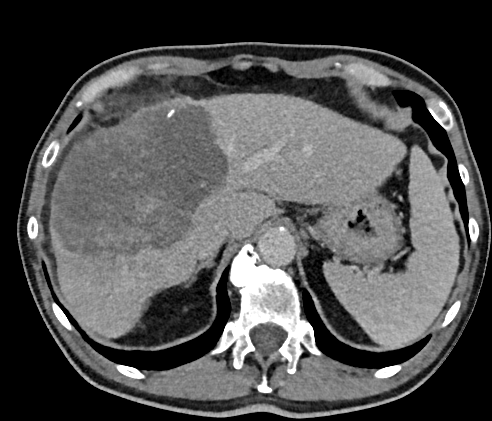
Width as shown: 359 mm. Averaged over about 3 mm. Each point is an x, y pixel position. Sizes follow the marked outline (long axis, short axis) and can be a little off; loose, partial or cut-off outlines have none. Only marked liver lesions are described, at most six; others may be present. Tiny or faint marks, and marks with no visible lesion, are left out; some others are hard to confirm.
Abdominal CT with intravenous contrast, portal venous phase, axial slice, soft-tissue window, W 360 L 60.
On this image: There is a poorly enhancing, hypoattenuating lesion mostly in the right hepatic lobe, measuring about 144 x 101 mm. Its attenuation is about 35 HU; the adjacent liver is about 85 HU.
Impression: Poorly enhancing, hypoattenuating lesion, 14.4 cm, mostly in the right hepatic lobe.